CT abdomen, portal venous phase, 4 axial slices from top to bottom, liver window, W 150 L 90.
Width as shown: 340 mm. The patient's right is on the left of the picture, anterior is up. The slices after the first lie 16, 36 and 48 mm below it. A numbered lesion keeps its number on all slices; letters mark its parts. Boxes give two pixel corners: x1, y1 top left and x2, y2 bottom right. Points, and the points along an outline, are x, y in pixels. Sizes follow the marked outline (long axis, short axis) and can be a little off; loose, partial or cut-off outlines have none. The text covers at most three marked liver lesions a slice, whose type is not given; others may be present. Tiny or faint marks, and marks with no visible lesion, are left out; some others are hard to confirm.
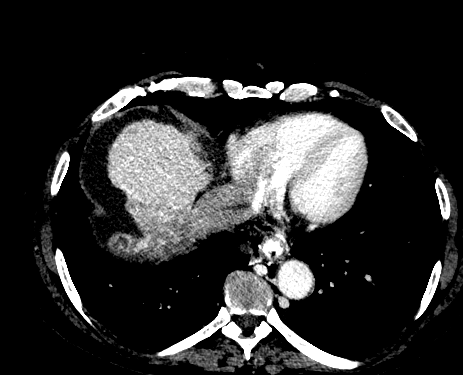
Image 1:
This slice shows at least two marked areas that join into one lesion outside it. (1a) Large hypoattenuating part, in the liver, at (220, 205). (1b) Ovoid hypoattenuating part, 22 by 14 mm, in the right lobe, within x1=108 y1=234 x2=137 y2=252. Part 1a measures about 90 HU against about 110 HU in the liver around it. Its outline is notched, as when neighboring lesions touch.
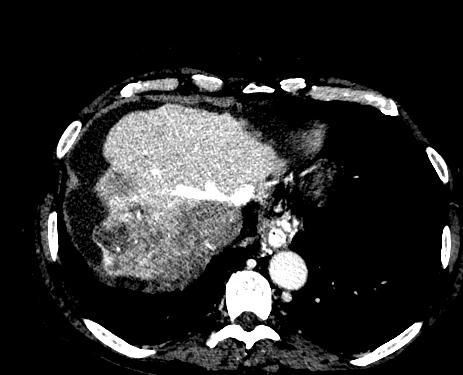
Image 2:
This slice shows two marked liver lesions. (1) Large hypoattenuating lesion, mostly in the right hepatic lobe, at (151, 243). (2) Hypoattenuating focal lesion in the right lobe, at (115, 184). It is larger on the slices below. Lesion 1's attenuation is about 90 HU; the adjacent liver is about 115 HU. It enhances unevenly, from about 60 to 120 HU.
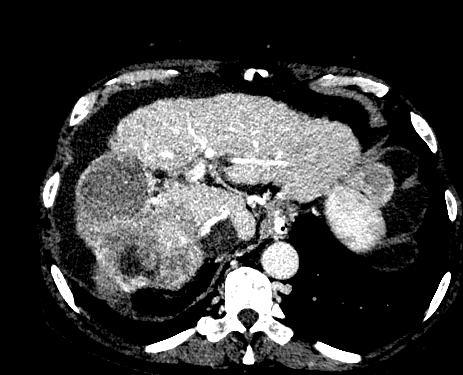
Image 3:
Two focal liver lesions are marked on this slice. (2) 59 by 50 mm round hypoattenuating lesion in the right liver lobe, within x1=78 y1=156 x2=148 y2=222. (1) Hypoattenuating mass lesion, in the right lobe, at (137, 254). Lesion 2's attenuation is about 80 HU; the adjacent liver is about 110 HU.
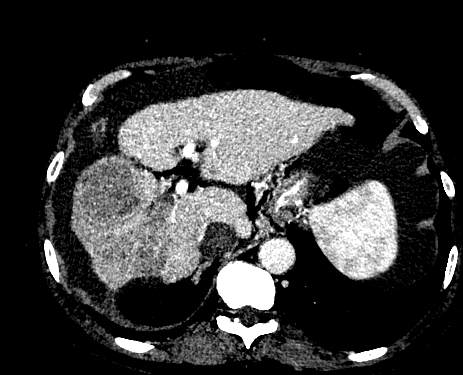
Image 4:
This slice shows two marked liver lesions. (2) Round hypoattenuating lesion, 55 by 48 mm, in the right lobe, within x1=76 y1=158 x2=143 y2=225. (1) Faintly hypoattenuating lesion, in the right liver lobe, at (150, 251). Lesion 2 measures about 85 HU against about 110 HU in the liver around it.
Impression: These slices show two marked liver lesions in the right lobe.